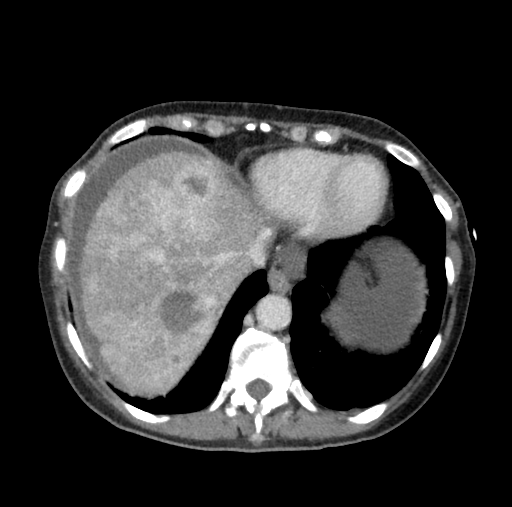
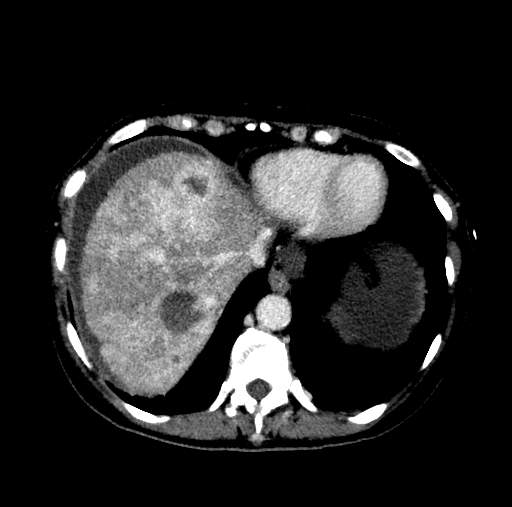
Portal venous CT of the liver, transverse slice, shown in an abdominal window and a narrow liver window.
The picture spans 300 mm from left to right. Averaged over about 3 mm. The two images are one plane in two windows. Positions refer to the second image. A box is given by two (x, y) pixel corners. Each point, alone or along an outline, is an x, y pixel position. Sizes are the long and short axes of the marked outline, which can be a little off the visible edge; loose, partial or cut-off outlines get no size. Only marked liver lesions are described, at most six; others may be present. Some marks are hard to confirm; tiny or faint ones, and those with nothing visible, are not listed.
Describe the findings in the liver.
At least three marked liver lesions are seen on this slice. (1) 27 x 24 mm poorly enhancing, hypoattenuating lesion mostly in the right hepatic lobe, outline (177, 290) (186, 290) (194, 294) (197, 306) (202, 314) (200, 320) (181, 333) (173, 333) (167, 330) (160, 319) (160, 305) (163, 299) (169, 293). (2) Lobulated faintly hypoattenuating lesion in the liver, at (163, 172). (3) Poorly enhancing, hypoattenuating focal lesion, in the liver, at (198, 185).
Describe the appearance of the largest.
Lesion 1 measures about 45 HU against about 100 HU in the liver around it. It is well circumscribed.